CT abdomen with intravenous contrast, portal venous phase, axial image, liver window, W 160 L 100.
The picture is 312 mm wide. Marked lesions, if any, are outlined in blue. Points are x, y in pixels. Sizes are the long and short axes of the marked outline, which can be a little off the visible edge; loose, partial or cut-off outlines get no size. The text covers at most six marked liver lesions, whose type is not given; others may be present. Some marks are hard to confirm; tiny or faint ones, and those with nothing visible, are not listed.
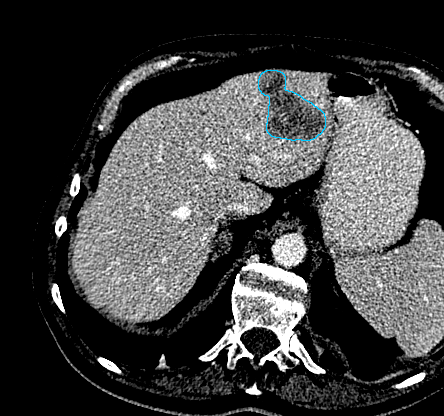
Description: There is a lobulated hypoattenuating lesion in the left liver lobe, measuring about 5.8 x 3.4 cm overall. It measures about 70 HU against about 115 HU in the liver around it. Its outline is notched, as when neighboring lesions touch.
Summary: Lobulated hypoattenuating lesion in the left liver lobe, up to 5.8 cm here.